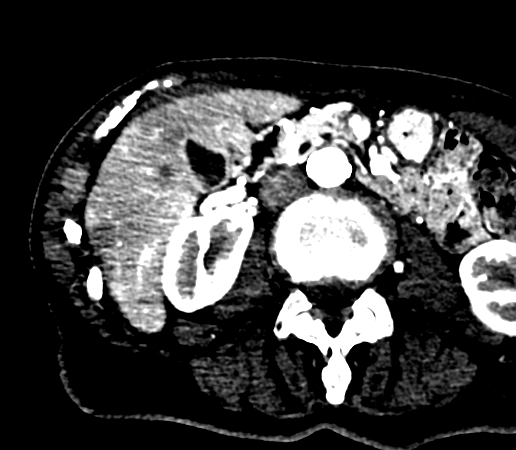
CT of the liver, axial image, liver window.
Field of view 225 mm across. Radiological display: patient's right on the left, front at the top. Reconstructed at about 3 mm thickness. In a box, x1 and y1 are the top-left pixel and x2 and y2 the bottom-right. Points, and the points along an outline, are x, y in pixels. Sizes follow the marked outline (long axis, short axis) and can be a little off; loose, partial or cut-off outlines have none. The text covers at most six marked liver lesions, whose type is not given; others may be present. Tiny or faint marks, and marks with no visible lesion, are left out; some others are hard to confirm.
Description: This slice shows a hypoattenuating lesion in the right liver lobe. It is larger on the slices below. It lies at (165, 171).
IMPRESSION: Hypoattenuating lesion in the right liver lobe on this slice.